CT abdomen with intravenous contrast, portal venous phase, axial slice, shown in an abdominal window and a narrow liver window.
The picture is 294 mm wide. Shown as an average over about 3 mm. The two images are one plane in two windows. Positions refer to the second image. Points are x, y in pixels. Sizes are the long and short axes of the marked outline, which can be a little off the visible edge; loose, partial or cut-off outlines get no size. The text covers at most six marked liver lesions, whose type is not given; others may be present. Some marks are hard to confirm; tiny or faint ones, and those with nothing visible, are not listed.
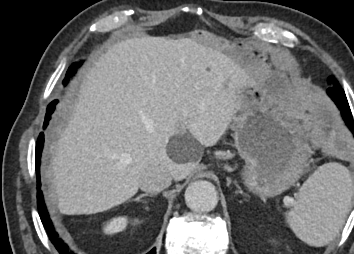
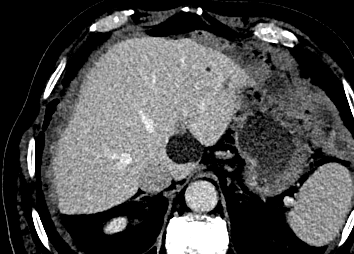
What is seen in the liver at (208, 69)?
Hypoattenuating lesion in the left hepatic lobe, about 0.3 cm. It is too small to characterize.
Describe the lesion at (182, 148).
Rounded hypoattenuating lesion in the liver, about 2.9 x 2.7 cm. It measures about 15 HU against about 100 HU in the liver around it. Its margin is well defined.